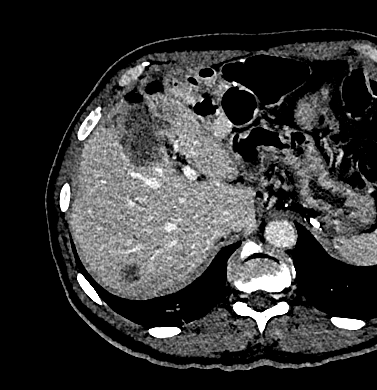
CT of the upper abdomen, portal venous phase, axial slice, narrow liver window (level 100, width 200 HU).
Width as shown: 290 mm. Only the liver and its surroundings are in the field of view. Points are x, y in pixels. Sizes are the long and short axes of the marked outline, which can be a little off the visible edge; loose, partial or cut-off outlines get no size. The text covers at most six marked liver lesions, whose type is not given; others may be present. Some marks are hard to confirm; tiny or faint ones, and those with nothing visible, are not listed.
{"findings": "This slice shows at least two marked liver lesions. (1) Hypoattenuating mass lesion mainly in the right lobe, at (143, 132). (2) 16 by 15 mm hypoattenuating, poorly enhancing lesion in the right hepatic lobe, toward the back, at (130, 273).", "appearance": "Lesion 1 measures about 60 HU against about 110 HU in the liver around it. It enhances only in part, measuring from about 35 to 100 HU.", "impression": "Multiple liver lesions in the right lobe."}